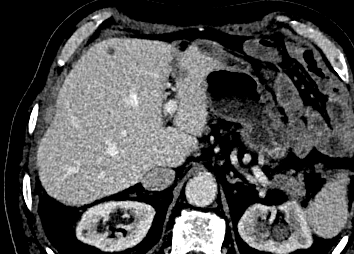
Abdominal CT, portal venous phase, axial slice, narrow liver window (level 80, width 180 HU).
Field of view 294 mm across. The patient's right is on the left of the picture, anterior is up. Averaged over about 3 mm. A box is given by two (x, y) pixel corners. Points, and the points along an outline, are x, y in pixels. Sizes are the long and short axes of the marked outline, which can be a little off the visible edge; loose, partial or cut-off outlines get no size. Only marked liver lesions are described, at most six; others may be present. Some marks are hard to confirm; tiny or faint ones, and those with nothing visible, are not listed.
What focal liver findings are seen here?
Hypoattenuating focal lesion in the liver. This slice passes near its lower end.
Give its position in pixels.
Location on the image: (111, 51).